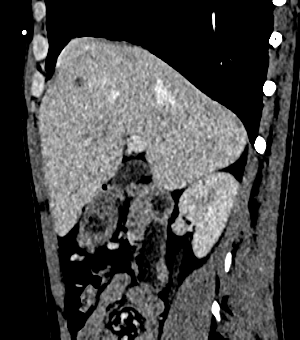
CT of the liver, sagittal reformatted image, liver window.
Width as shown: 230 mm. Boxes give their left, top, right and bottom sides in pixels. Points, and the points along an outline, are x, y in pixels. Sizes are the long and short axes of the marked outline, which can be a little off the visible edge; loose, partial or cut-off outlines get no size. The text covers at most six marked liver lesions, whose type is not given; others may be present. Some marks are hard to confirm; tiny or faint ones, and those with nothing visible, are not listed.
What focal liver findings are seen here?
This plane shows a hypoattenuating lesion in the liver, about 9 mm. It is too small to characterize.
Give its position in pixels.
It lies within left=74, top=77, right=83, bottom=87.